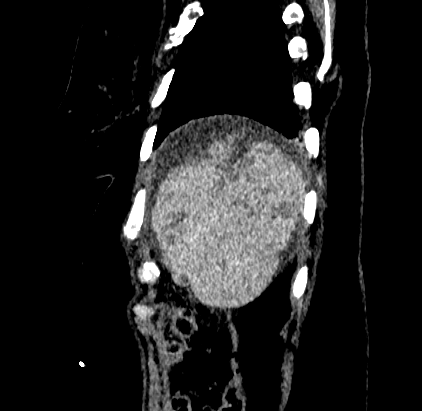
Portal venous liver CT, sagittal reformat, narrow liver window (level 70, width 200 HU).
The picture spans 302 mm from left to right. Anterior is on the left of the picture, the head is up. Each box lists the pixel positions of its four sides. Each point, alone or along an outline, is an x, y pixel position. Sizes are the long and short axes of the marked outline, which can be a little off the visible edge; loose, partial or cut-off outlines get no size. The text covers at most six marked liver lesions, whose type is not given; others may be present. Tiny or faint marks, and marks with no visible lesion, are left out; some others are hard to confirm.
Findings: This plane shows three marked liver lesions. (1) Hypoattenuating lesion in the right liver lobe, posteriorly, at (286, 209). (2) Hypoattenuating, poorly enhancing focal lesion in the right lobe, at (179, 217). (3) 4 mm hypoattenuating focal lesion in the right liver lobe, outline (264, 189) (267, 189) (267, 192) (263, 193) (262, 192). At this size, lesion 3 is too small to characterize. Lesion 1 measures about 65 HU against about 95 HU in the liver around it.
IMPRESSION: Multiple liver lesions in the right lobe. All are hypoattenuating to the liver.